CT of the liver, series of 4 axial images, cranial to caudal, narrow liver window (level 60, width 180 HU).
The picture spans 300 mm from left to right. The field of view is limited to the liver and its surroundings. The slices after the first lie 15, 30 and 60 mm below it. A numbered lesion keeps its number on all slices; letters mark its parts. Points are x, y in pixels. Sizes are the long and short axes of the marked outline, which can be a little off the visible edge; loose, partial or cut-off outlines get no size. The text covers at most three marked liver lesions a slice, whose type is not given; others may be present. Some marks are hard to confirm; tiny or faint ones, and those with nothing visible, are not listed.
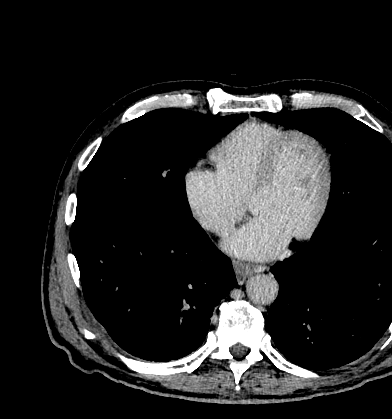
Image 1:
No focal liver lesion is marked on this slice.
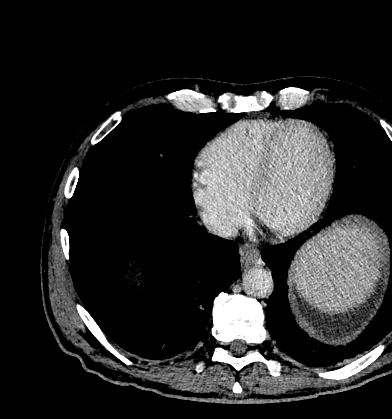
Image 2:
No focal liver lesion is marked on this slice.
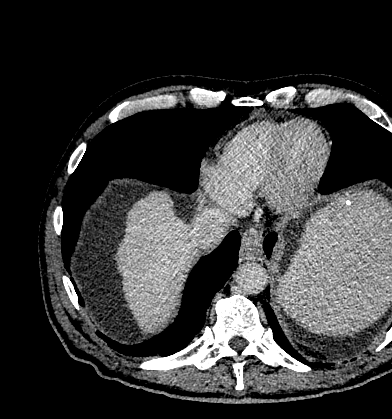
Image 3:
No focal liver lesion is marked on this slice.
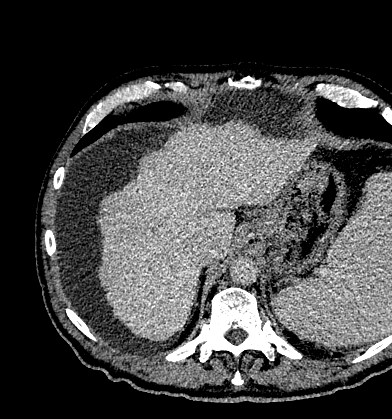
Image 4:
No focal liver lesion is marked on this slice.
Conclusion: No focal liver lesion is marked in this scan.